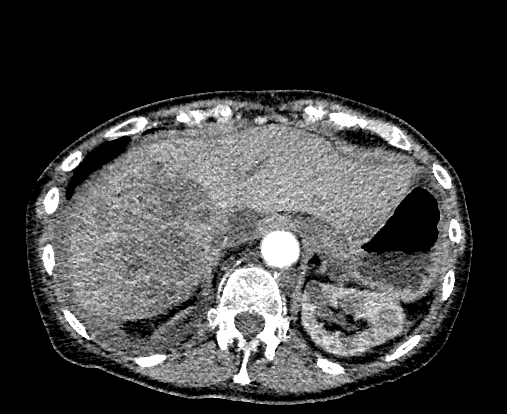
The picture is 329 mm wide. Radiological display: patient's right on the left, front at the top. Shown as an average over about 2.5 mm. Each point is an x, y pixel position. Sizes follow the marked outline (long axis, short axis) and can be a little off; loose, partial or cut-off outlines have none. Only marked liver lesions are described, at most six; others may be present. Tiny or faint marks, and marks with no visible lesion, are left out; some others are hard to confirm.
CT of the liver, axial slice, liver window.
Findings: Large mass mainly in the right lobe. It could be a cluster of lesions or two adjacent lesions that have merged. It lies at (165, 262).
IMPRESSION: Large mass mainly in the right lobe.